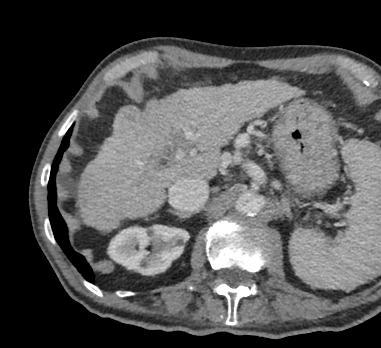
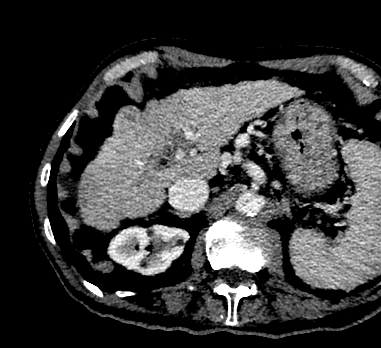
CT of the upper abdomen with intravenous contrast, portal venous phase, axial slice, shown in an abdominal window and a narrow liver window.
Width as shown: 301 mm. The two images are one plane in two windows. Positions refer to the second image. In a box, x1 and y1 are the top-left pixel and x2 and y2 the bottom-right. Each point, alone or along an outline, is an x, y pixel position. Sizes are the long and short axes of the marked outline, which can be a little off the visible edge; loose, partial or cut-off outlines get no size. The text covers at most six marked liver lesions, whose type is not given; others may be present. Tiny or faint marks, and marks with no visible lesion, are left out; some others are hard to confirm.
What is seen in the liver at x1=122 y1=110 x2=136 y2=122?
Oval hypoattenuating lesion in the right hepatic lobe, about 12 by 10 mm. It measures about 70 HU against about 90 HU in the liver around it.
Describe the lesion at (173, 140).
Faintly hypoattenuating lesion in the liver. Its attenuation is about 75 HU; the adjacent liver is about 90 HU.